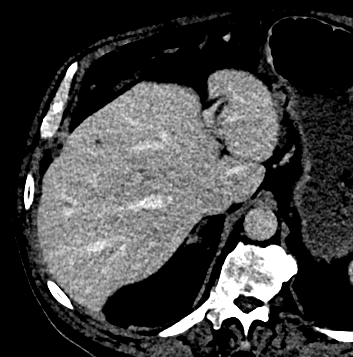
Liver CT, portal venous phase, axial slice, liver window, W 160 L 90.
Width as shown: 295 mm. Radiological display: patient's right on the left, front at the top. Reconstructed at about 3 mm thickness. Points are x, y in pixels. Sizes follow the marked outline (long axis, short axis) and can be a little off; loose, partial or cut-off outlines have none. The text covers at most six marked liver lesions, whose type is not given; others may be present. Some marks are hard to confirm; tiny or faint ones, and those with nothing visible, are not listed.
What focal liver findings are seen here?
This slice shows a hypoattenuating lesion in the right hepatic lobe, about 5 mm. At this size it is too small to characterize.
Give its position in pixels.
It lies at (97, 141).